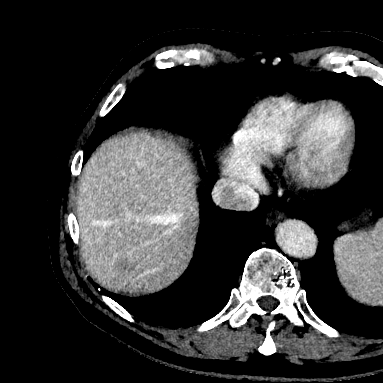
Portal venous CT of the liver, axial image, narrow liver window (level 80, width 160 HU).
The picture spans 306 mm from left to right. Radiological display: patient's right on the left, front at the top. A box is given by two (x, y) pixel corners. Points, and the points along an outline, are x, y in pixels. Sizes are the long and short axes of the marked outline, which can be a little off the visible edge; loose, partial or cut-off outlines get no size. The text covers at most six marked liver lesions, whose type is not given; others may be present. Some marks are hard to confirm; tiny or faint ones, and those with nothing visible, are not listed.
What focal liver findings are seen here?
This slice shows a hypoattenuating focal lesion in the right liver lobe, posteriorly.
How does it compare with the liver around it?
It is hypoattenuating to the liver parenchyma by about 20 HU (80 versus 100 HU).
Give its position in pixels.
It lies at (124, 266).